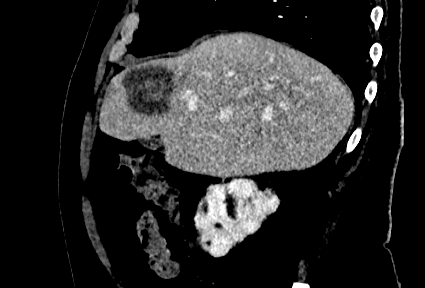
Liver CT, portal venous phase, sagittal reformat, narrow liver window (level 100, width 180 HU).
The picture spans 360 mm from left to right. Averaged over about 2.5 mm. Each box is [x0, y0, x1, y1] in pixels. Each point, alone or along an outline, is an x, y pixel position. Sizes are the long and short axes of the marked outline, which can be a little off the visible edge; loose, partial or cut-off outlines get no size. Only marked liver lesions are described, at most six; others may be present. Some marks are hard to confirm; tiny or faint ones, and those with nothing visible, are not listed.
Findings: There is a rounded hypoattenuating, poorly enhancing mass in the liver, measuring about 49 x 47 mm. It is hypoattenuating to the liver parenchyma by about 55 HU (50 versus 105 HU). It lies within [121, 64, 174, 115].
Impression: Rounded hypoattenuating, poorly enhancing mass in the liver, up to 4.9 cm here.